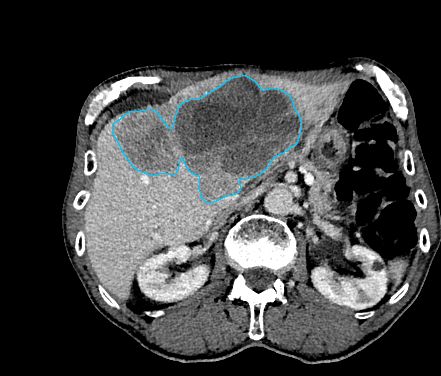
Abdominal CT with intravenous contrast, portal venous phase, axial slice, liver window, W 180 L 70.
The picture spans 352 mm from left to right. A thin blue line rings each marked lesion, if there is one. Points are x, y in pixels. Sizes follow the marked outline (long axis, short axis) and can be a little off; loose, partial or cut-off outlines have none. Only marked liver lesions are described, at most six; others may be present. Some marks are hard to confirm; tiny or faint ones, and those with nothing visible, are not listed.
Description: There is a poorly enhancing, hypoattenuating lesion in the liver, measuring about 150 by 91 mm overall. It is hypoattenuating to the liver parenchyma by about 40 HU (50 versus 90 HU). Its outline is notched, as when neighboring lesions touch.
Summary: Poorly enhancing, hypoattenuating lesion, 15.0 cm, in the liver.